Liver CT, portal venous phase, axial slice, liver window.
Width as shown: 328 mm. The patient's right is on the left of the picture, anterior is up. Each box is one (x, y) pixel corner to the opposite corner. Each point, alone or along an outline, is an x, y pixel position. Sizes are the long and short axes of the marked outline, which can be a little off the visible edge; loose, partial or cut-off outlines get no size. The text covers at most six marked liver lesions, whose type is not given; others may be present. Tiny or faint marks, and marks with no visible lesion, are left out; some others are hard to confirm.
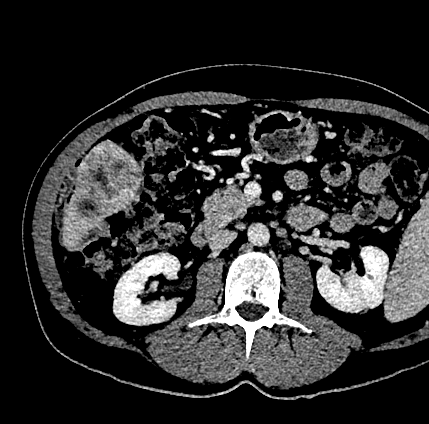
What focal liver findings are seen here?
This slice shows a lobulated hypoattenuating mass in the right lobe. This slice passes near its lower end.
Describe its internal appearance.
It is hypoattenuating to the liver parenchyma by about 20 HU (60 versus 80 HU). It enhances only in part, measuring from about 20 to 85 HU. It may consist of adjoining lesions.
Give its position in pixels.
Position: (108, 173).